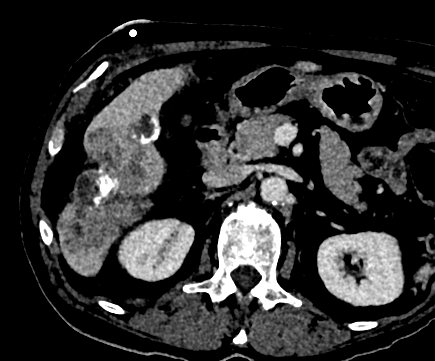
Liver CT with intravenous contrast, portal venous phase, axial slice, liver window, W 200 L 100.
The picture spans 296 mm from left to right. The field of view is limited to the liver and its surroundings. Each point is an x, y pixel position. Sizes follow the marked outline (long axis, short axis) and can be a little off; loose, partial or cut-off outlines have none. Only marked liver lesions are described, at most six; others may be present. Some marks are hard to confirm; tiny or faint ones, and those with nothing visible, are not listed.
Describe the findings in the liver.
Large lesion in the right hepatic lobe, abutting the liver capsule.
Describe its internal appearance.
It is heterogeneous, ranging from about 40 to 130 HU. It may consist of adjoining lesions.
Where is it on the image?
It lies at (94, 214).